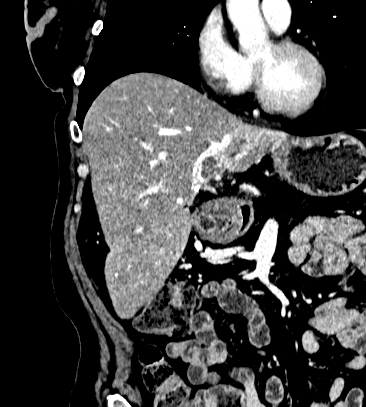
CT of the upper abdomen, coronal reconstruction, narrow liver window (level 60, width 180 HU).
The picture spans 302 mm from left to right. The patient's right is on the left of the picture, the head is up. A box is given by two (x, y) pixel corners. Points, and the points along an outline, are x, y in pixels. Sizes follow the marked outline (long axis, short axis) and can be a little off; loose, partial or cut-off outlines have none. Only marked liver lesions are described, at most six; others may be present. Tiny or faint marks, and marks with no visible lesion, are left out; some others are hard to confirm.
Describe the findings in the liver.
A hypoattenuating lesion is seen in the liver; it measures about 14 x 13 mm on this plane.
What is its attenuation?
It is well circumscribed.
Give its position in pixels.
Its edge follows (207, 156) (211, 156) (212, 159) (216, 162) (214, 166) (215, 167) (214, 170) (203, 170) (202, 162).